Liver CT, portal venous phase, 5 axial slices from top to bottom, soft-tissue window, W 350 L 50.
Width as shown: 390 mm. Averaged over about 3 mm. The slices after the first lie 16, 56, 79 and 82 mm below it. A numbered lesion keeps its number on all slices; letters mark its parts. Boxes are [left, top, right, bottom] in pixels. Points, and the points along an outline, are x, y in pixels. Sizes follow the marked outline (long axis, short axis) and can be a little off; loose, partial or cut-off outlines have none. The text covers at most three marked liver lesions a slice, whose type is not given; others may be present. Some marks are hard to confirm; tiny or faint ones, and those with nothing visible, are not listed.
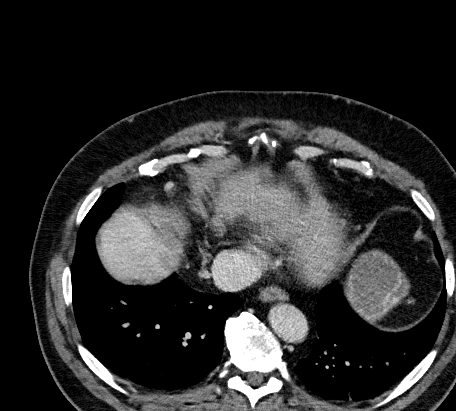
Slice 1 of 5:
(1) Lobulated hypoattenuating lesion in the liver. It is hypoattenuating to the liver parenchyma by about 35 HU (60 versus 95 HU). It could be a cluster of lesions or two adjacent lesions that have merged. It lies at (173, 234).
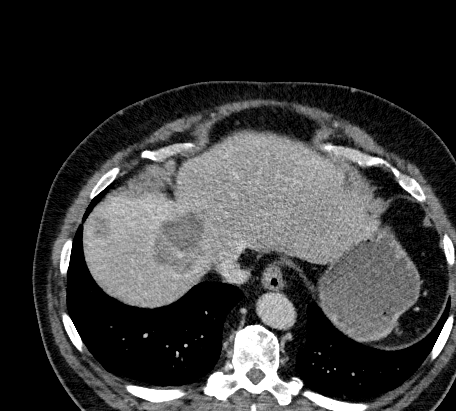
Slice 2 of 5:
Two focal liver lesions are marked on this slice. (1) 5.4 x 4.2 cm poorly enhancing, hypoattenuating lesion in the liver, within [154, 212, 203, 271]. (2) 2.0 x 1.6 cm hypoattenuating lesion in the right hepatic lobe, within [91, 216, 110, 237]. Lesion 1's attenuation is about 50 HU; the adjacent liver is about 95 HU.
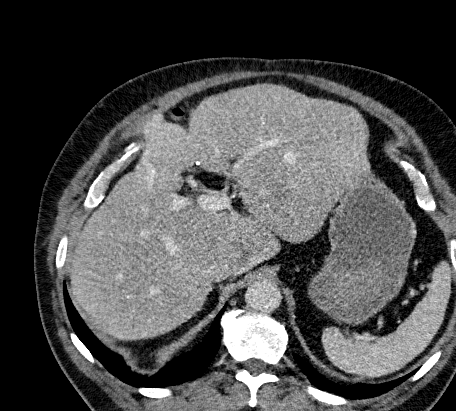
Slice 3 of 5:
(3) There is a hypoattenuating lesion in the liver. It is hypoattenuating to the liver parenchyma by about 25 HU (60 versus 85 HU). It enhances only in part, measuring from about 20 to 100 HU. Position: (239, 255).
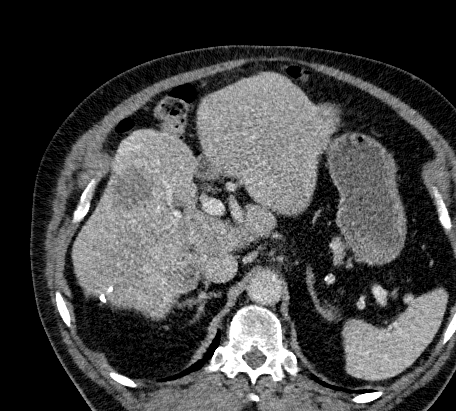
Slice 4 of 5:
Two marked liver lesions are seen on this slice. (4) Round hypoattenuating, poorly enhancing mass lesion, 4.1 x 3.5 cm, mainly in the right lobe, within [111, 166, 153, 210]. (5) Hypoattenuating lesion, mainly in the right lobe, at (181, 271). Lesion 4 is hypoattenuating to the liver parenchyma by about 45 HU (50 versus 95 HU).
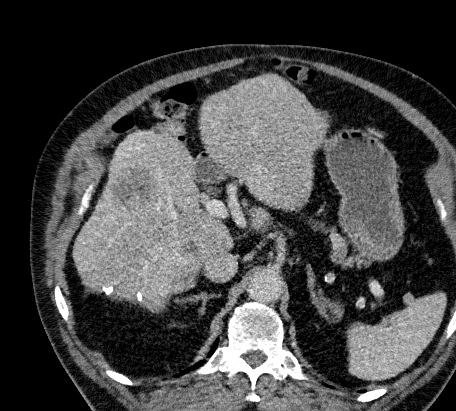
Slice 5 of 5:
This slice shows two marked liver lesions. (4) 4.1 x 3.5 cm round hypoattenuating, poorly enhancing mass mainly in the right lobe, within [110, 167, 154, 209]. (5) Lesion with heterogeneous contrast enhancement, mainly in the right lobe, at (180, 269). Lesion 4's attenuation is about 55 HU; the adjacent liver is about 100 HU.
IMPRESSION: These slices show five marked liver lesions.